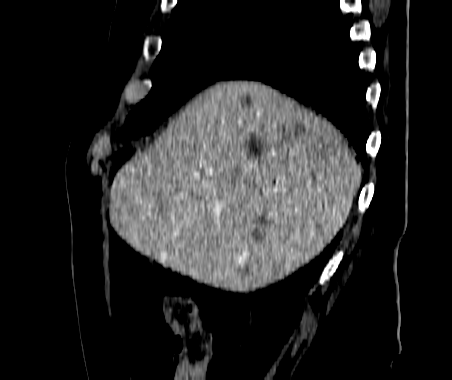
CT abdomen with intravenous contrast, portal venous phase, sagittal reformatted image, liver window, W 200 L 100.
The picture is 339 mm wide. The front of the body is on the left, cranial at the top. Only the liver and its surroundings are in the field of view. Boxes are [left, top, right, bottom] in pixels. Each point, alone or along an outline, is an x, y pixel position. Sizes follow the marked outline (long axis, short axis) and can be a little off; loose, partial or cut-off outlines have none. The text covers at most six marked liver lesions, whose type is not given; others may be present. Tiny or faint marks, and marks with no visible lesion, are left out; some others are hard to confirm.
This plane shows six marked liver lesions. (1) 21 x 16 mm hypoattenuating, poorly enhancing focal lesion in the right liver lobe, within [245, 132, 267, 159]. (2) Hypoattenuating lesion, 22 x 11 mm, in the right lobe, within [252, 212, 270, 239]. (3) Hypoattenuating lesion, in the right lobe, toward the back, at (297, 129). (4) Hypoattenuating lesion in the right hepatic lobe, at (236, 172). (5) Hypoattenuating focal lesion, 10 x 9 mm, in the right hepatic lobe, within [239, 96, 251, 107]. (6) Hypoattenuating lesion, in the right lobe, at (242, 271). Lesion 1's attenuation is about 50 HU; the adjacent liver is about 105 HU.